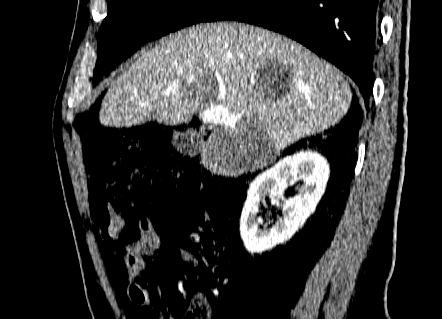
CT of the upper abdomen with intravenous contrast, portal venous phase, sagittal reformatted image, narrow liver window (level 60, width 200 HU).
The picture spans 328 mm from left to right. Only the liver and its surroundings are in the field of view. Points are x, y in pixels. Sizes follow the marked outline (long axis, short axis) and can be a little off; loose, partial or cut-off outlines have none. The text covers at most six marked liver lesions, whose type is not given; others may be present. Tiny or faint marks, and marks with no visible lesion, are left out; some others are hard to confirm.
{"findings": "This plane shows three marked liver lesions. (1) Poorly enhancing, hypoattenuating mass lesion, 51 x 42 mm, in the right liver lobe, subcapsular, at (243, 147). (2) 33 x 30 mm round hypoattenuating, poorly enhancing mass lesion in the right liver lobe, at (273, 81). (3) Hypoattenuating mass mostly in the right hepatic lobe, at (205, 89).", "appearance": "Lesion 1's attenuation is about 50 HU; the adjacent liver is about 85 HU.", "impression": "Three liver lesions in the right lobe on this plane. All are hypoattenuating to the liver."}